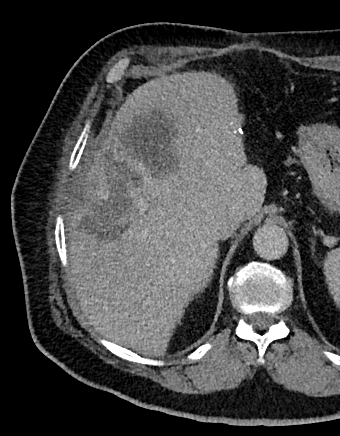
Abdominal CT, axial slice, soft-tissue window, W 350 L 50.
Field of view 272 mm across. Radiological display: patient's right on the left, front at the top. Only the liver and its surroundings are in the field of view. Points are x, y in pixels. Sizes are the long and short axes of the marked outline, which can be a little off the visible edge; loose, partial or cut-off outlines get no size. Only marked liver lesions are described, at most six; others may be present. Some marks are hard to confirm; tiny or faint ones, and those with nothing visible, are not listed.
FINDINGS: This slice shows two marked areas that join into one lesion outside it. (1a) Large lobulated hypoattenuating part in the right lobe, at (107, 219). (1b) 5.7 x 4.7 cm hypoattenuating part in the liver, at (149, 138). Part 1a measures about 30 HU against about 60 HU in the liver around it. It may consist of adjoining lesions.